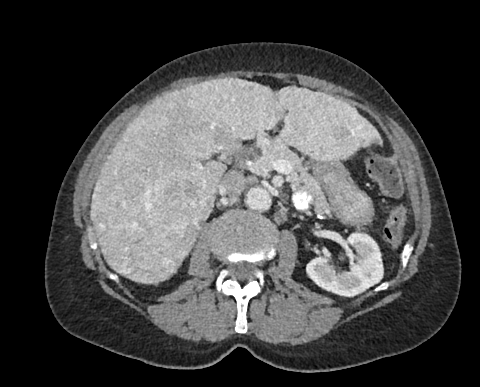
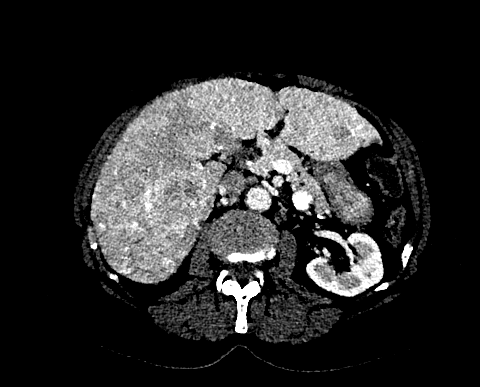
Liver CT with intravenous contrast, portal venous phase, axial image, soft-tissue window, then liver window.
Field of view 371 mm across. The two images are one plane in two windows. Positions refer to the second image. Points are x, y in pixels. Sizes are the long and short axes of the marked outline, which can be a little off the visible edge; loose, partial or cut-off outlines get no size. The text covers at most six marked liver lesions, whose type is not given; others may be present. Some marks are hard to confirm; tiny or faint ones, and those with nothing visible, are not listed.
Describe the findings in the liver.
There are at least five marked areas on this slice; they are parts of at least four liver lesions. (1) Mildly hypoattenuating lesion in the liver, at (179, 128). (2a) Hypoattenuating part, in the right hepatic lobe, at (171, 193). (3) Hypoattenuating lesion, 1.5 x 1.5 cm, in the left liver lobe, at (221, 136). (2b) 1.4 x 1.2 cm hypoattenuating part in the liver, at (190, 188). (4) Round hypoattenuating lesion, 1.3 x 1.2 cm, in the left hepatic lobe, at (340, 133).
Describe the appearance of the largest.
Lesion 1's attenuation is about 105 HU; the adjacent liver is about 115 HU.